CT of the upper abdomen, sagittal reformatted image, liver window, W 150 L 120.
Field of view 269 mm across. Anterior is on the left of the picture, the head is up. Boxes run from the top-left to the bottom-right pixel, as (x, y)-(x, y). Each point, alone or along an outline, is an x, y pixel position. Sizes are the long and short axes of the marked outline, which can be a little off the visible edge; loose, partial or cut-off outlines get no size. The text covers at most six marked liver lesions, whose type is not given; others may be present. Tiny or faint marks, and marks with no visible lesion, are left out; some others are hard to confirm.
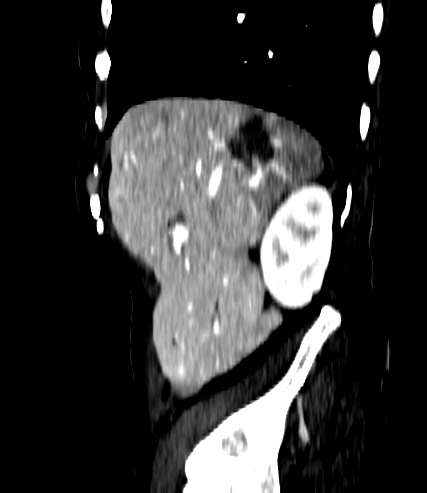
FINDINGS: A hypoattenuating mass is seen in the right liver lobe; it measures about 34 x 28 mm on this plane. Its attenuation is about 50 HU; the adjacent liver is about 125 HU. Location on the image: (229, 115)-(272, 166).
Summary: Hypoattenuating mass in the right liver lobe, up to 3.4 cm here.